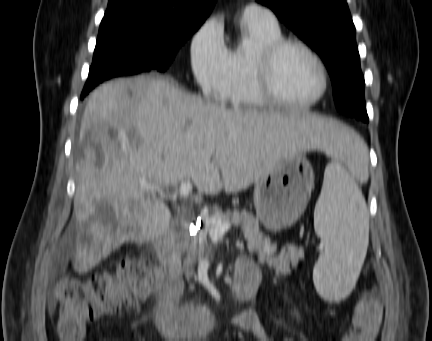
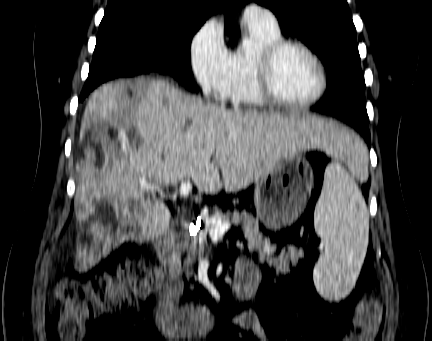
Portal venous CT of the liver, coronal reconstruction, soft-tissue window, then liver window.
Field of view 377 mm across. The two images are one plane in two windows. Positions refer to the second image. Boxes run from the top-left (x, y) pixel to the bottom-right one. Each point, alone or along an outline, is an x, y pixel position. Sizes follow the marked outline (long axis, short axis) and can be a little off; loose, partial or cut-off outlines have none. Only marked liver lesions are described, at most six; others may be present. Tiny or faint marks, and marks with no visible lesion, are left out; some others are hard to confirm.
Findings: There are at least three marked areas on this plane; they are parts of at least two liver lesions. (1a) Large hypoattenuating part in the right liver lobe, subcapsular, at (104, 221). (1b) Large lobulated hypoattenuating part, in the right lobe, at (95, 148). (2) 8 x 6 mm hypoattenuating lesion in the liver, within (186, 117) to (191, 125). Lesion 2 is too small to characterize. Part 1a's attenuation is about 50 HU; the adjacent liver is about 75 HU. It enhances only in part, measuring from about 20 to 75 HU.
IMPRESSION: Multiple liver lesions. All are hypoattenuating to the liver.